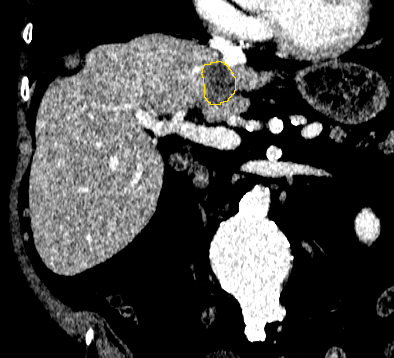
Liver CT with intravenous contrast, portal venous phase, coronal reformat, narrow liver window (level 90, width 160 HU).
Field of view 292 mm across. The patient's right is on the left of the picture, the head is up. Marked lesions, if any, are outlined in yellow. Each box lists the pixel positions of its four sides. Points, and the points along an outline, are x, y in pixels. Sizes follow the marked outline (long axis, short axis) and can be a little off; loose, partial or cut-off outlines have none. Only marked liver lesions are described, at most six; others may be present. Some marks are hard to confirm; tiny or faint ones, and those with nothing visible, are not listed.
This plane shows a hypoattenuating, poorly enhancing mass in the liver, about 3.2 x 2.4 cm. It measures about 60 HU against about 105 HU in the liver around it.